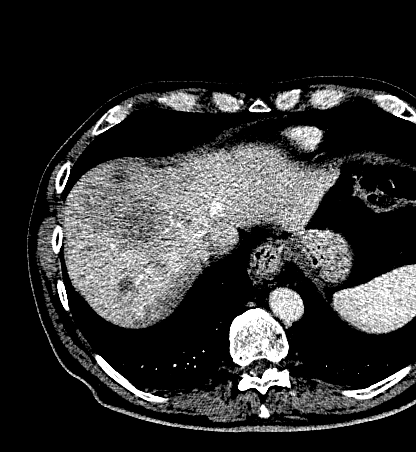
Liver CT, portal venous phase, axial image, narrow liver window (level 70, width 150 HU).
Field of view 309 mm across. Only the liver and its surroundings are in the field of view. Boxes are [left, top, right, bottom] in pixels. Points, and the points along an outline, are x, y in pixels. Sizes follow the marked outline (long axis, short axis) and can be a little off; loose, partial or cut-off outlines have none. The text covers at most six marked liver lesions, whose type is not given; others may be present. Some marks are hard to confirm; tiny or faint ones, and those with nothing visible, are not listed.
{"findings": "This slice shows three marked areas, which belong to two liver lesions. (1a) Large hypoattenuating part, mainly in the right lobe, at (139, 221). (2) Round hypoattenuating, poorly enhancing lesion, 1.2 x 1.0 cm, in the right lobe, within [118, 278, 132, 292]. (1b) Hypoattenuating part, in the right liver lobe, at (88, 205).", "appearance": "Part 1a measures about 65 HU against about 85 HU in the liver around it. It may consist of adjoining lesions.", "impression": "Multiple liver lesions in the right lobe. All are hypoattenuating to the liver."}